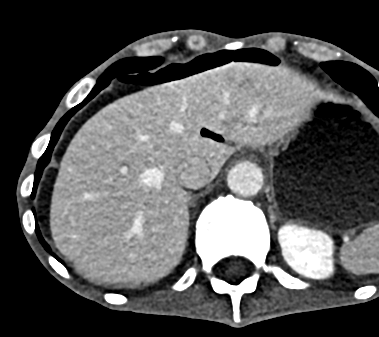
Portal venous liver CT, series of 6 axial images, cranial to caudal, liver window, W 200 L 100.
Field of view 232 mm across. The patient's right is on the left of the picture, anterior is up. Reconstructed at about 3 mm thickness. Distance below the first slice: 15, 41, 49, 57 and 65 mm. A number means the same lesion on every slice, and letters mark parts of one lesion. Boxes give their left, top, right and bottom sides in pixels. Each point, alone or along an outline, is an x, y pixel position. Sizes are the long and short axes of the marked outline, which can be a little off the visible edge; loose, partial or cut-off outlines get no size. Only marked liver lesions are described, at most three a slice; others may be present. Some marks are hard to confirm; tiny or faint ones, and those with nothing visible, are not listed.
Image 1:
No focal liver lesion is marked on this slice.
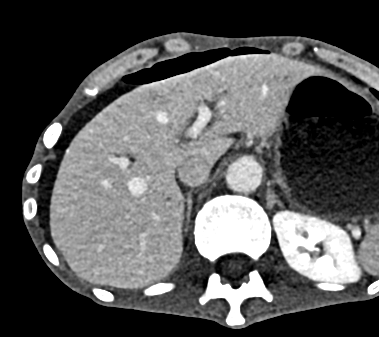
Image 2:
No marked lesion here.
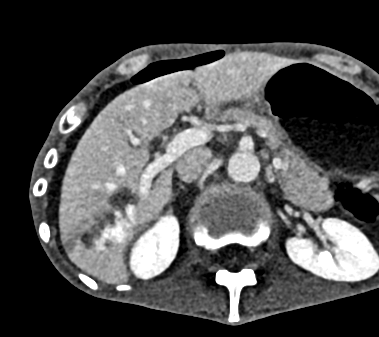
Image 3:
(1) Lesion with heterogeneous contrast enhancement in the right hepatic lobe, toward the back, about 44 by 22 mm. Its values run from about 50 to 190 HU. Position: left=84, top=189, right=139, bottom=250.
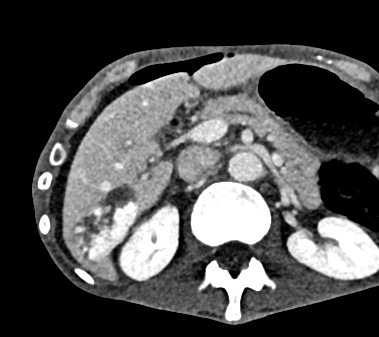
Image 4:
(1) Lesion with heterogeneous contrast enhancement in the right hepatic lobe, toward the back, about 50 by 32 mm. Its values run from about 45 to 200 HU. Location on the image: left=74, top=183, right=139, bottom=261.
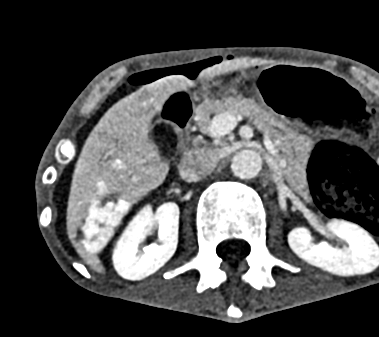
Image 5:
(1) There is a hyperattenuating mass in the right liver lobe, posteriorly, measuring about 39 by 22 mm. Its attenuation is about 180 HU; the adjacent liver is about 125 HU. It shows heterogeneous contrast enhancement, from about 130 to 205 HU. Location on the image: left=81, top=199, right=131, bottom=253.
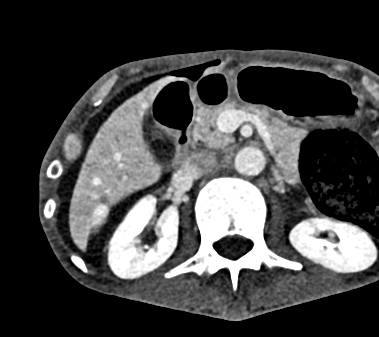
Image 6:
(1) There is an oval hyperattenuating lesion in the right lobe. It is larger on the slices above. Its attenuation is about 160 HU; the adjacent liver is about 125 HU. Location on the image: (101, 213).
Impression: One marked liver lesion is seen on these slices in the right lobe. It spans 45 mm transverse, 49 mm anteroposterior and 32 mm craniocaudal, volume about 22 mL.